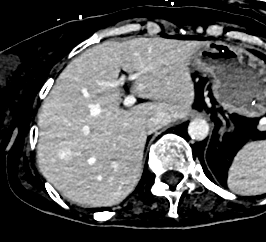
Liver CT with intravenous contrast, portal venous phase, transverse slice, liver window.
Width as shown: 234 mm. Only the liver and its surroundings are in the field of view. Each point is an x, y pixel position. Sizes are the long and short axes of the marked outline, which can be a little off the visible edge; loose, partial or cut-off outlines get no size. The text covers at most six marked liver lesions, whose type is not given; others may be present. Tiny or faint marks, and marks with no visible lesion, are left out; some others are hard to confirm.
Findings: This slice shows a round hyperattenuating focal lesion in the right hepatic lobe, about 1.2 x 1.1 cm. It is hyperattenuating to the liver parenchyma by about 30 HU (135 versus 105 HU). Position: (64, 154).
Conclusion: Round hyperattenuating focal lesion in the right hepatic lobe, up to 1.2 cm here.